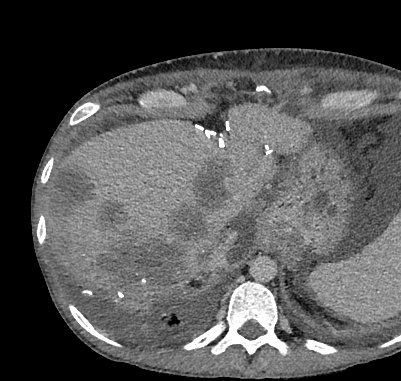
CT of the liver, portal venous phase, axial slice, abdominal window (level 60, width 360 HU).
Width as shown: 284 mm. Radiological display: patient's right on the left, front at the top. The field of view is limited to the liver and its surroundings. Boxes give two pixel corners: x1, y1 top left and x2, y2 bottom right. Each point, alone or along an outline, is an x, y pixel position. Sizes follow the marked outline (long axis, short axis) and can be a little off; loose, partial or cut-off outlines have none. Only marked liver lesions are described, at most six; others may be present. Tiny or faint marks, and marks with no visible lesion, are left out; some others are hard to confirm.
FINDINGS: There are three marked areas on this slice; they are parts of two liver lesions. (1a) Hypoattenuating, poorly enhancing part mainly in the right lobe, 122 by 77 mm overall, within x1=96 y1=158 x2=231 y2=292. (2) Poorly enhancing, hypoattenuating mass, 42 by 33 mm, in the right liver lobe, within x1=48 y1=164 x2=94 y2=220. (1b) Hypoattenuating part, 13 by 9 mm, in the liver, within x1=198 y1=246 x2=211 y2=262. Part 1a is hypoattenuating to the liver parenchyma by about 40 HU (40 versus 80 HU). Its outline is notched, as when neighboring lesions touch.
Conclusion: Multiple liver lesions, up to 12.2 cm here. All are hypoattenuating to the liver.